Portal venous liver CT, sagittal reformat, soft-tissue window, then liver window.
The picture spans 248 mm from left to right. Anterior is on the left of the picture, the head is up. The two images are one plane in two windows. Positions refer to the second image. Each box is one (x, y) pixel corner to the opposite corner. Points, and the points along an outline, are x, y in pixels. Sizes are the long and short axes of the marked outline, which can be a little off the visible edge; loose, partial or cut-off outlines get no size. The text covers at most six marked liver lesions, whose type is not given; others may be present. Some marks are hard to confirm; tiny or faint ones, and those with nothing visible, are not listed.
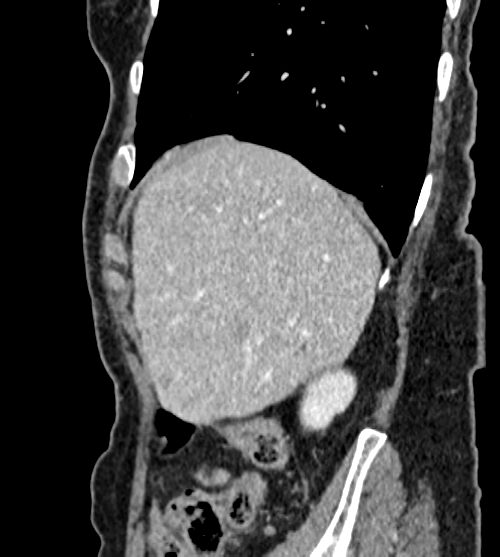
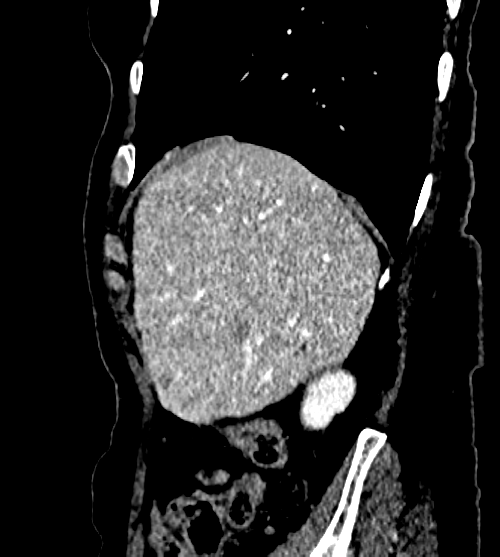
Description: There is a round hypoattenuating lesion in the right lobe, measuring about 10 x 9 mm. It is hypoattenuating to the liver parenchyma by about 35 HU (90 versus 125 HU). Its edge follows 237,319 248,323 248,334 243,338 233,334 232,325.
Summary: Round hypoattenuating lesion in the right lobe, up to 1.0 cm here.